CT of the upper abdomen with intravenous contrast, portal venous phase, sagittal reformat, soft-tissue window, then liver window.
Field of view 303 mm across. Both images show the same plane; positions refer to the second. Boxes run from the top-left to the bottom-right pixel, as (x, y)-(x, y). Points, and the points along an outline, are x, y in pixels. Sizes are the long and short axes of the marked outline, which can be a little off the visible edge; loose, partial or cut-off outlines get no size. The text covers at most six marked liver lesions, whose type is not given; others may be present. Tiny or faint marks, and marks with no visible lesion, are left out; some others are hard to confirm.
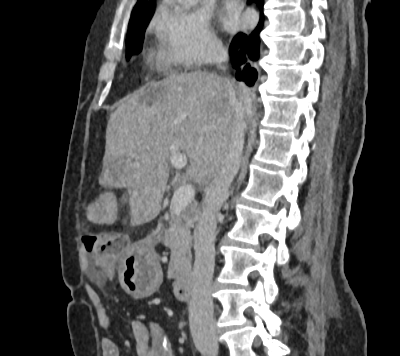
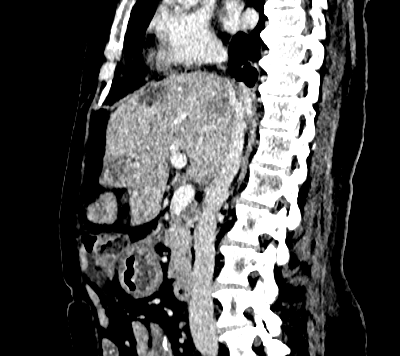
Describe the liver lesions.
Three marked liver lesions are seen on this plane. (1) Oval poorly enhancing, hypoattenuating focal lesion in the left hepatic lobe, at (157, 94). This plane passes near its edge. (2) Hypoattenuating lesion, in the left hepatic lobe, at (118, 164). (3) Hypoattenuating focal lesion, in the liver, at (217, 105).
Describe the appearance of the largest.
Lesion 1's attenuation is about 45 HU; the adjacent liver is about 80 HU.